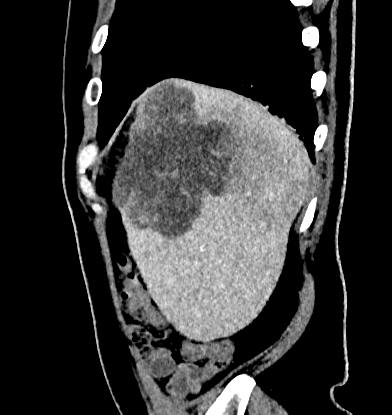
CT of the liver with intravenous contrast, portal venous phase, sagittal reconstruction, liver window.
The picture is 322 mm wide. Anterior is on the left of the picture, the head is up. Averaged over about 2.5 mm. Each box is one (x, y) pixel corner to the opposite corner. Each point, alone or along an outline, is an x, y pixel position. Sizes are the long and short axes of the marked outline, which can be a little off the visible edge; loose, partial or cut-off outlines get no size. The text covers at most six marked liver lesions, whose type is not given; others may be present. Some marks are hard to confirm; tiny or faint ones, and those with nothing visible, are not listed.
This plane shows a large poorly enhancing, hypoattenuating mass in the right liver lobe, abutting the liver capsule. It is hypoattenuating to the liver parenchyma by about 50 HU (35 versus 85 HU). It lies at (174, 161).